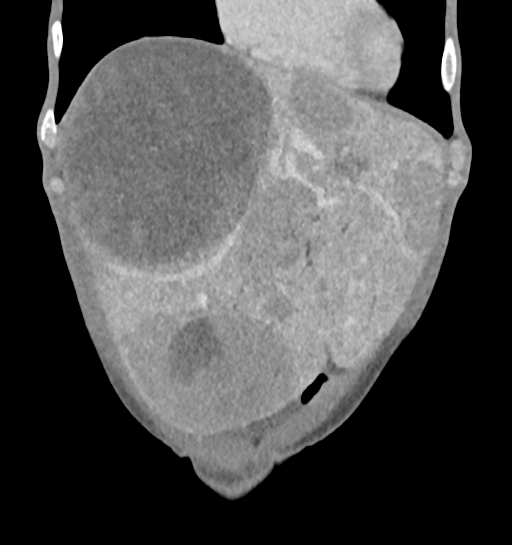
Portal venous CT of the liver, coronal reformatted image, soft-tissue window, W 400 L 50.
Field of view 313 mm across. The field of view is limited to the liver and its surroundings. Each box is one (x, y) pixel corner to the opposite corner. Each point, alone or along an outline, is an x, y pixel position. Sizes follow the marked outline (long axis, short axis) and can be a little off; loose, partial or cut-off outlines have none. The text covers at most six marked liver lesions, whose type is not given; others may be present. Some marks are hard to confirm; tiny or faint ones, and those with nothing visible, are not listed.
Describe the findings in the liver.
Four focal liver lesions are marked on this plane. (1) Large lobulated hypoattenuating mass lesion in the liver, abutting the liver capsule, at (166, 143). (2) Large lobulated hypoattenuating lesion in the liver, at (214, 372). (3) Hypoattenuating lesion, 4.7 x 3.6 cm, in the left hepatic lobe, outline 299,69 316,70 336,83 350,106 352,120 347,127 338,131 334,135 326,136 325,138 314,138 313,136 307,135 292,122 288,115 287,97 292,79 296,70. (4) Lobulated hypoattenuating lesion, in the left liver lobe, at (414, 181).
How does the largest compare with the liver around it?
Lesion 1 measures about 40 HU against about 110 HU in the liver around it. It is partially enhancing, ranging from about 20 to 90 HU. Its outline is notched, as when neighboring lesions touch.